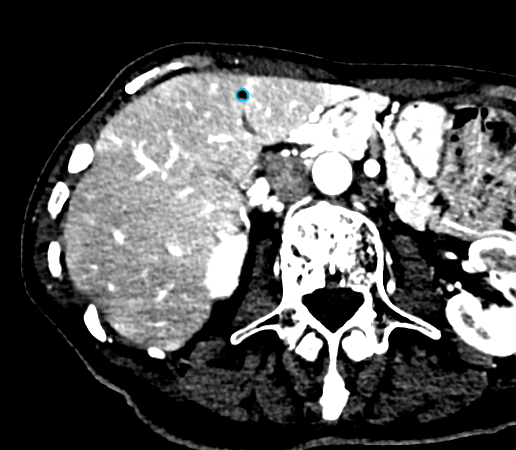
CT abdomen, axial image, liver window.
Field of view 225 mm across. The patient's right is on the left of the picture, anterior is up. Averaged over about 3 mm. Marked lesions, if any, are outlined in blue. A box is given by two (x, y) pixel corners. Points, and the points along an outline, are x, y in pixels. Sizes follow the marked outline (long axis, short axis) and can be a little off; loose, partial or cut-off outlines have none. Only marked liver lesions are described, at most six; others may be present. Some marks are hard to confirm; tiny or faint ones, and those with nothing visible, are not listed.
{"findings": "Hypoattenuating lesion in the liver, about 5 mm. At this size it is too small to characterize.", "impression": "Hypoattenuating lesion in the liver, 5 mm on this slice."}